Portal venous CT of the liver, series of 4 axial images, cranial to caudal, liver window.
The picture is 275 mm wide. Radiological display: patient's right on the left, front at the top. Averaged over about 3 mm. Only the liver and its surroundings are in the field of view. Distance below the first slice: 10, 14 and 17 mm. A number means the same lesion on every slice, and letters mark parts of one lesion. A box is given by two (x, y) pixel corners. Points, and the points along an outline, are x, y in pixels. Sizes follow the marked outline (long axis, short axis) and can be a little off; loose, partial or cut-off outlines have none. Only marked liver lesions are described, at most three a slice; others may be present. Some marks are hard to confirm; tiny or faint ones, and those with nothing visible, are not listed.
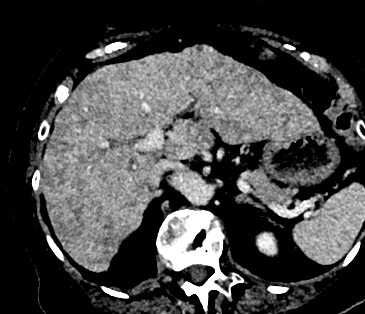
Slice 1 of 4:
(1) Hypoattenuating focal lesion in the left liver lobe, subcapsular, about 6 mm. It is too small to characterize. Position: (196, 45)-(202, 51).
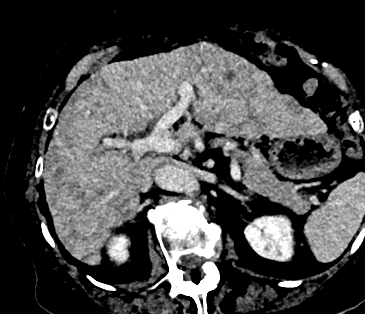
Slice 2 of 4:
(2) Round poorly enhancing, hypoattenuating lesion in the left liver lobe, about 10 x 8 mm. It measures about 50 HU against about 90 HU in the liver around it. Position: (223, 70)-(235, 80).
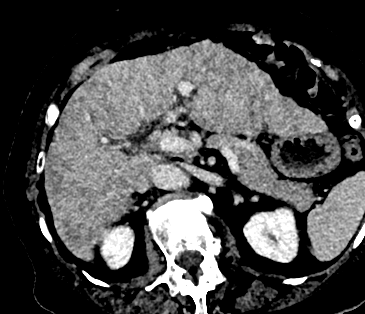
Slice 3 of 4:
(3) There is a hypoattenuating focal lesion in the right hepatic lobe, posteriorly. It measures about 70 HU against about 90 HU in the liver around it. It lies at (73, 236).
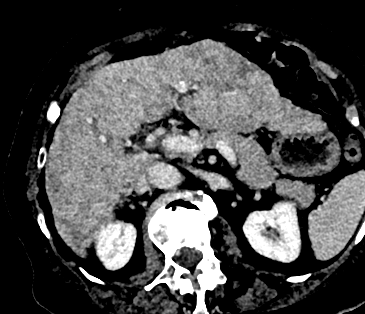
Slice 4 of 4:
This slice shows at least two marked liver lesions. (3) Slightly hypoattenuating lesion, in the right hepatic lobe, posteriorly, at (76, 238). (4) Faintly hypoattenuating lesion, in the right hepatic lobe, at (53, 179). Lesion 3 is hypoattenuating to the liver parenchyma by about 15 HU (70 versus 85 HU).
Conclusion: Four marked liver lesions are seen on these slices in both lobes.